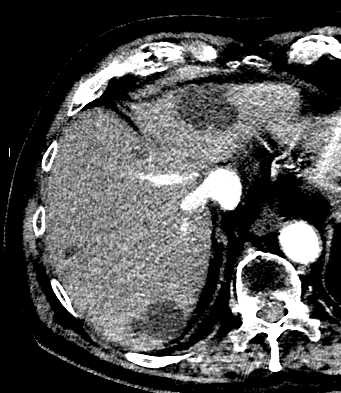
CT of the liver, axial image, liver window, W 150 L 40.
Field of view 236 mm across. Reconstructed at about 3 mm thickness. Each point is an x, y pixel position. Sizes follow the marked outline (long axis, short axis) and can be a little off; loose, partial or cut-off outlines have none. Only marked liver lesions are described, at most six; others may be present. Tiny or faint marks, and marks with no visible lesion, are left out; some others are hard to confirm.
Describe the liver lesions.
This slice shows four marked liver lesions. (1) 4.1 x 3.1 cm hypoattenuating lesion in the liver, at (199, 107). (2) Hypoattenuating lesion, in the right hepatic lobe, toward the back, at (159, 321). (3) Oval hypoattenuating lesion, 1.0 x 0.7 cm, in the right lobe, at (71, 250). (4) 0.8 cm hypoattenuating lesion in the right lobe, at (139, 154).
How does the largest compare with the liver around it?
Lesion 1 measures about 10 HU against about 50 HU in the liver around it.